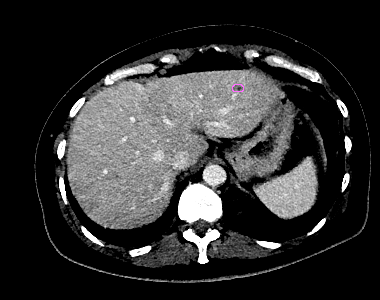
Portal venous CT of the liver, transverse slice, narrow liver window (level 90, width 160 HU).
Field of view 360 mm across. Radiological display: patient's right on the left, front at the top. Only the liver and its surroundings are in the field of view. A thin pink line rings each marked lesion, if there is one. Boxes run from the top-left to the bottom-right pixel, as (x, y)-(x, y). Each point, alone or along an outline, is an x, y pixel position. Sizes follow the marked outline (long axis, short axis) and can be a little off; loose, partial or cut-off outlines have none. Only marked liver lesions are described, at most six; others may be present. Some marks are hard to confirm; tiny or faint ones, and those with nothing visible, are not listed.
This slice shows a hypoattenuating lesion in the left liver lobe, about 9 by 6 mm. It is too small to characterize.